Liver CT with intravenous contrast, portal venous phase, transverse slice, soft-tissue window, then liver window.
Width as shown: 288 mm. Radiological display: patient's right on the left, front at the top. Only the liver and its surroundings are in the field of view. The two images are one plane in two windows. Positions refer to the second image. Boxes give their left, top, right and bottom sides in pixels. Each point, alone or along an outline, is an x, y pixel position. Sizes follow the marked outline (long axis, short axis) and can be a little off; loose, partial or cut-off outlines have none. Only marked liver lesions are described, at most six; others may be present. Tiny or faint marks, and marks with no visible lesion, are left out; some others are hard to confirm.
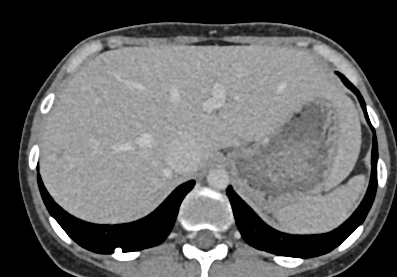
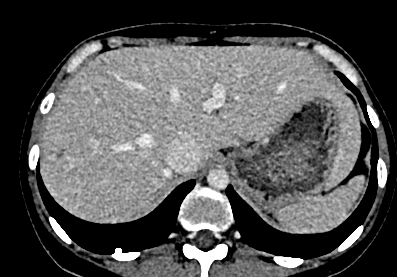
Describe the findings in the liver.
This slice shows a hypoattenuating lesion in the right hepatic lobe. This slice passes near its lower end.
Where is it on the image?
It lies at (60, 152).